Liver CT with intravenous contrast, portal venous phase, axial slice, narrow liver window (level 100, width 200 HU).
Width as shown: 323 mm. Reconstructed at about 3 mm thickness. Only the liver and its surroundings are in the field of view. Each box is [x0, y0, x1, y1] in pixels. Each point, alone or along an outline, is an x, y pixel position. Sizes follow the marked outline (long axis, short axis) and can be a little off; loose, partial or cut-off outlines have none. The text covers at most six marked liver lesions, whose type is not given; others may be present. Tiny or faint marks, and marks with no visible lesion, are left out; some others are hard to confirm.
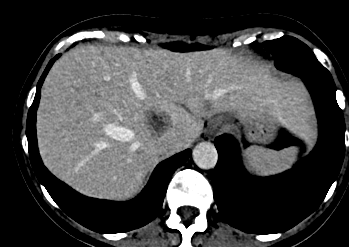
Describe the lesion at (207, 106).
Rounded hypoattenuating lesion in the liver, about 11 by 10 mm. It is hypoattenuating to the liver parenchyma by about 30 HU (80 versus 110 HU).
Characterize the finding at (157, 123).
Hypoattenuating lesion in the liver, about 28 by 25 mm. It is hypoattenuating to the liver parenchyma by about 40 HU (70 versus 110 HU).